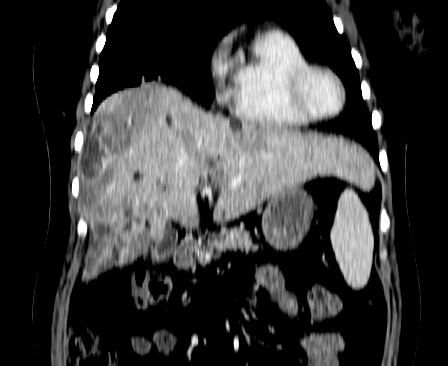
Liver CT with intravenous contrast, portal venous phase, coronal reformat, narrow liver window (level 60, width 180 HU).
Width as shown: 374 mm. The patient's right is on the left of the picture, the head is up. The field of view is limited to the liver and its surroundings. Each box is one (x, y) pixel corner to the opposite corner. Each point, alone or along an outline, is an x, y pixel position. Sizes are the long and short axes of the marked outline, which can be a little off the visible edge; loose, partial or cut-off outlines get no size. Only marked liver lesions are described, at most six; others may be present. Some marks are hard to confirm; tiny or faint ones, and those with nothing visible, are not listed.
Description: There are at least nine marked areas on this plane; they are parts of at least eight liver lesions. (1) Large hypoattenuating lesion, in the right lobe, at (112, 135). (2) Large hypoattenuating lesion in the right liver lobe, at (106, 243). (3a) Mildly hypoattenuating part in the left hepatic lobe, at (257, 138). This plane passes near its edge. (3b) Hypoattenuating part in the left liver lobe, at (210, 165). Only its margin lies in this plane. (4) Ovoid hypoattenuating lesion, 14 by 10 mm, in the left liver lobe, within (230, 117) to (241, 131). (5) Hypoattenuating lesion, 10 by 7 mm, in the liver, within (134, 171) to (141, 182). Lesion 1 is hypoattenuating to the liver parenchyma by about 30 HU (50 versus 80 HU). It enhances only in part, measuring from about 20 to 70 HU. It may consist of adjoining lesions.
Impression: Multiple liver lesions in both lobes. All are hypoattenuating to the liver.